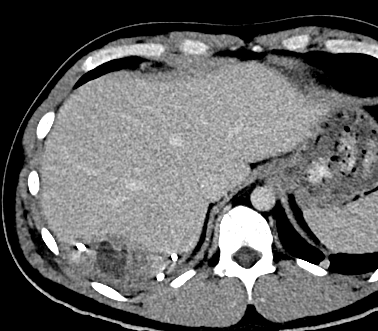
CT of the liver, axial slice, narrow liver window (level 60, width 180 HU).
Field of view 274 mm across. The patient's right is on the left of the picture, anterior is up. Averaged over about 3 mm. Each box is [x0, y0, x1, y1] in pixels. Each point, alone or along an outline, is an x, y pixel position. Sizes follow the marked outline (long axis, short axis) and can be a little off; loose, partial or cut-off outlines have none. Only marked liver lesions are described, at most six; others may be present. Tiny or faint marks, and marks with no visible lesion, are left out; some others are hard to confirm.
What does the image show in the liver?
This slice shows a hypoattenuating mass in the right hepatic lobe, toward the back, about 4.7 x 3.4 cm.
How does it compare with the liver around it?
It is hypoattenuating to the liver parenchyma by about 35 HU (45 versus 80 HU). It is heterogeneous, ranging from about 10 to 70 HU.
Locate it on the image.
Its edge follows 111,233 118,233 126,236 139,246 140,249 147,253 149,259 149,274 143,286 133,287 109,280 94,269 92,263 95,253 94,244.